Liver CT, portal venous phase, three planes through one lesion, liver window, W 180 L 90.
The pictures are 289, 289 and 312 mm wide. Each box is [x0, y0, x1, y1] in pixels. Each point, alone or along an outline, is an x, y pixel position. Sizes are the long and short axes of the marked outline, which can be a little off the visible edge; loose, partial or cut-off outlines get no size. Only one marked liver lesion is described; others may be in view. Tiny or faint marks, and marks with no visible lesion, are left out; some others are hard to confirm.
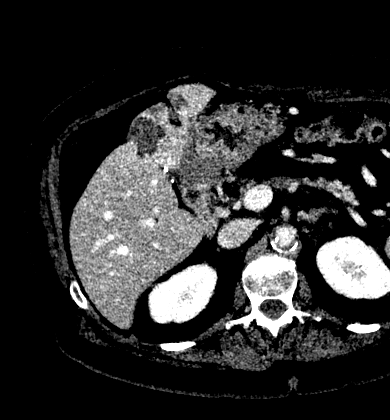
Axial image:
There is an ovoid hypoattenuating lesion in the liver, measuring about 12 x 9 mm. It is hypoattenuating to the liver parenchyma by about 55 HU (65 versus 120 HU). Its outline runs through 173,93 179,93 181,95 184,99 183,106 176,107 174,105 171,101 171,95.
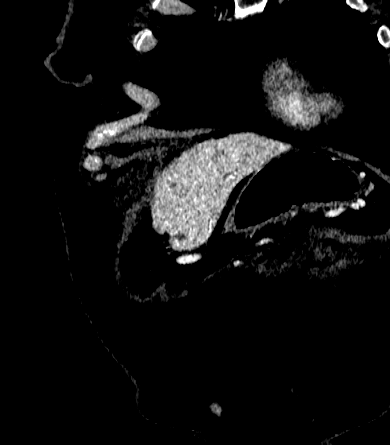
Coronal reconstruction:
Position: (175, 236).
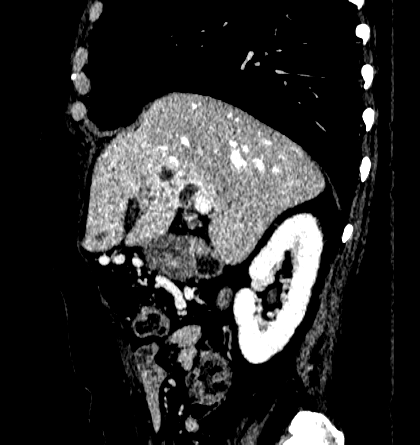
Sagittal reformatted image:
9 x 6 mm. Its outline runs through 97,233 106,233 106,239 98,239 95,236.
Summary: Ovoid hypoattenuating lesion in the liver.